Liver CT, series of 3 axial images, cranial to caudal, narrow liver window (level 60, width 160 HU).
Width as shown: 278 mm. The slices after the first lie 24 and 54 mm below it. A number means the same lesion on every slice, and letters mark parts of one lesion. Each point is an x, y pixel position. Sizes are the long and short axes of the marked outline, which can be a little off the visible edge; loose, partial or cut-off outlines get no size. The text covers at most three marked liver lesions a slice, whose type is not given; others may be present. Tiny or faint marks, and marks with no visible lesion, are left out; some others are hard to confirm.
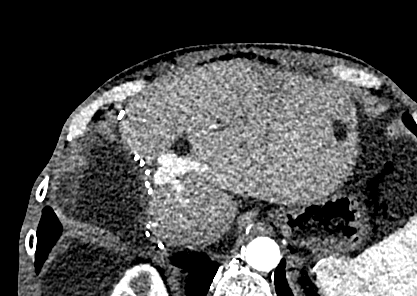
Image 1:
This slice shows two marked liver lesions. (1) 14 x 13 mm round hypoattenuating lesion in the liver, at (181, 146). (2) Hypoattenuating lesion, 14 x 11 mm, in the liver, at (340, 130). Lesion 1 measures about 10 HU against about 70 HU in the liver around it. It is well circumscribed.
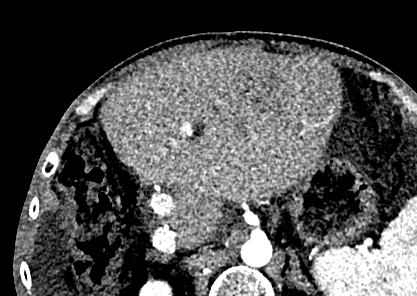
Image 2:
No liver lesion is outlined on this slice.
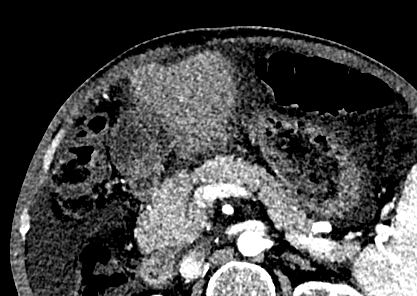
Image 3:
No focal liver lesion is marked on this slice.
IMPRESSION: The scan holds two marked liver lesions.